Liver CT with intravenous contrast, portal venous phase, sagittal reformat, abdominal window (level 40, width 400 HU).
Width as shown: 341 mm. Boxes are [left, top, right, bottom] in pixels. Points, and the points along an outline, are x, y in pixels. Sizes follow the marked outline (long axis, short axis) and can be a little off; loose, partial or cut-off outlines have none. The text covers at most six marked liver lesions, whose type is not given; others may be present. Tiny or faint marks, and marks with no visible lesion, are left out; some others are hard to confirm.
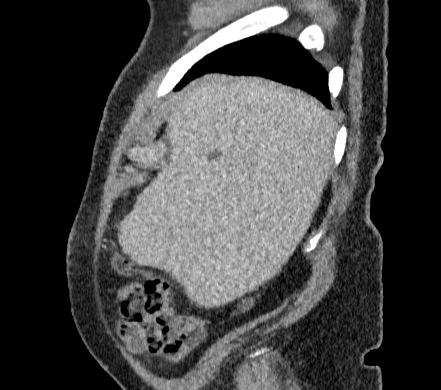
FINDINGS: Round hypoattenuating lesion in the right liver lobe, about 12 x 10 mm. Its attenuation is about 25 HU; the adjacent liver is about 95 HU. Its margin is well defined. It lies within [207, 150, 221, 161].
Impression: Round hypoattenuating lesion, 1.2 cm, in the right liver lobe.